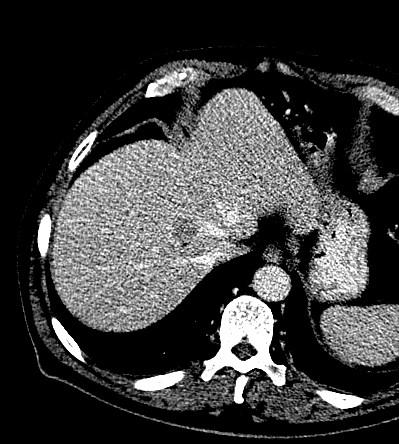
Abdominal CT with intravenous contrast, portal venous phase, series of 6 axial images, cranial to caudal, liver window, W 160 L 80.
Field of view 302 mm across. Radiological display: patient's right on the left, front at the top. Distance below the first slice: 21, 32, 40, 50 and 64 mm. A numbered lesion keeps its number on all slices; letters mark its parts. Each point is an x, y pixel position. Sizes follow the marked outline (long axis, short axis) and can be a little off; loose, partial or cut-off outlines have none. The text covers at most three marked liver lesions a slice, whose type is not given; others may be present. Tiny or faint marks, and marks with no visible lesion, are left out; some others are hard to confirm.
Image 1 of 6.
(1) Hypoattenuating lesion in the liver, about 2.1 x 1.9 cm. Its attenuation is about 75 HU; the adjacent liver is about 100 HU.
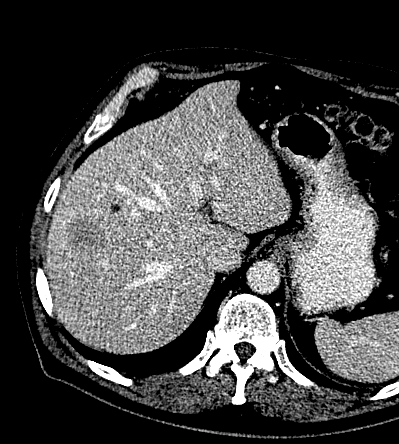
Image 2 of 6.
Two marked liver lesions are seen on this slice. (2) Hypoattenuating lesion, 3.1 x 2.4 cm, in the right lobe, at (84, 235). (3) 0.6 cm hypoattenuating focal lesion in the right lobe, at (115, 208). Lesion 3 is too small to characterize. Lesion 2 is hypoattenuating to the liver parenchyma by about 20 HU (80 versus 100 HU).
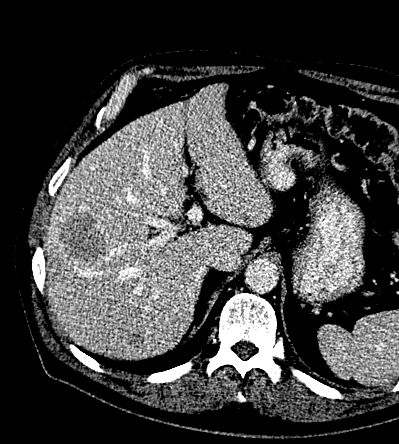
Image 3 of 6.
This slice shows at least two marked liver lesions. (2) 3.9 x 3.3 cm rounded hypoattenuating mass lesion in the right lobe, at (80, 235). (4) 1.2 x 1.1 cm round hypoattenuating lesion in the right liver lobe, at (136, 339). Lesion 2 measures about 75 HU against about 100 HU in the liver around it.
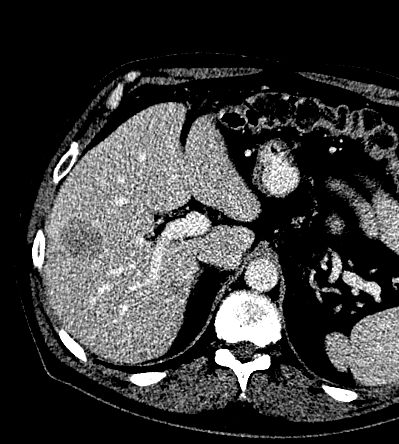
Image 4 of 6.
Two focal liver lesions are marked on this slice. (2) Hypoattenuating lesion, 3.4 x 2.8 cm, in the right lobe, at (81, 239). (5) Hypoattenuating focal lesion, in the right hepatic lobe, at (175, 288). Lesion 2 measures about 75 HU against about 100 HU in the liver around it.
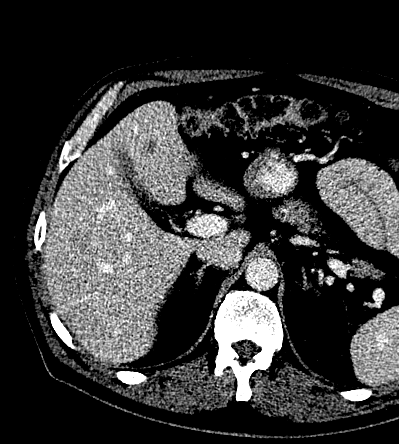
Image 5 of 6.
(6) This slice shows a hypoattenuating lesion in the liver. It is larger on the slices below. It is hypoattenuating to the liver parenchyma by about 40 HU (60 versus 100 HU). Position: (149, 147).
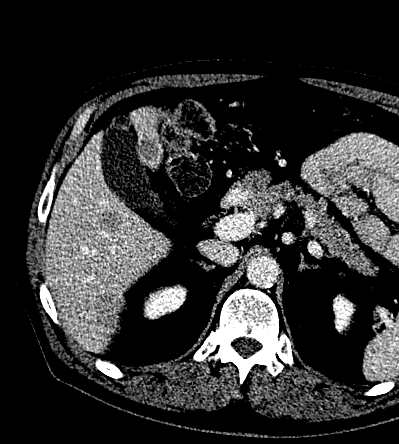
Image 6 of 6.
Three marked liver lesions are seen on this slice. (7) Mildly hypoattenuating focal lesion, in the right lobe, at (107, 307). (8) Rounded hypoattenuating focal lesion, 1.8 x 1.5 cm, in the right hepatic lobe, at (110, 221). (6) Hypoattenuating lesion, 1.8 x 1.4 cm, in the liver, at (149, 150). Lesion 7 measures about 75 HU against about 90 HU in the liver around it.
Conclusion: These slices show eight marked liver lesions. The largest is 3.7 x 3.6 x 3.6 cm in extent (transverse x anteroposterior x craniocaudal), about 23 mL.